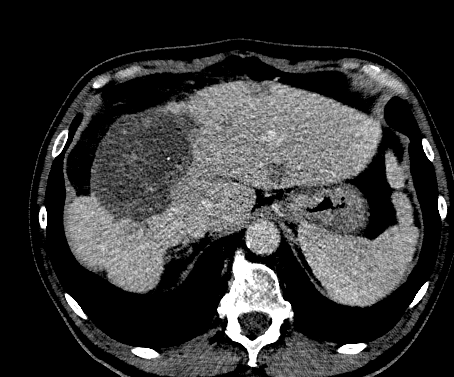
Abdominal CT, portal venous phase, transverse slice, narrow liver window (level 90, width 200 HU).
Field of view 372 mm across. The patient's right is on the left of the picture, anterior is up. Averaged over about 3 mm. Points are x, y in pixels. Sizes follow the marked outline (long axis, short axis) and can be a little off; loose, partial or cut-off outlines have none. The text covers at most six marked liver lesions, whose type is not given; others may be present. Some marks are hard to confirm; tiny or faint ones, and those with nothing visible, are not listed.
Description: Three focal liver lesions are marked on this slice. (1) Ovoid hypoattenuating, poorly enhancing lesion, 107 by 72 mm, mostly in the right hepatic lobe, at (147, 154). (2) 19 by 18 mm hypoattenuating lesion in the left lobe, at (277, 172). (3) Hypoattenuating lesion, in the left liver lobe, abutting the liver capsule, at (262, 88). Lesion 1's attenuation is about 45 HU; the adjacent liver is about 100 HU.
IMPRESSION: Three liver lesions in both lobes, the largest 10.7 cm on this slice. All are hypoattenuating to the liver.